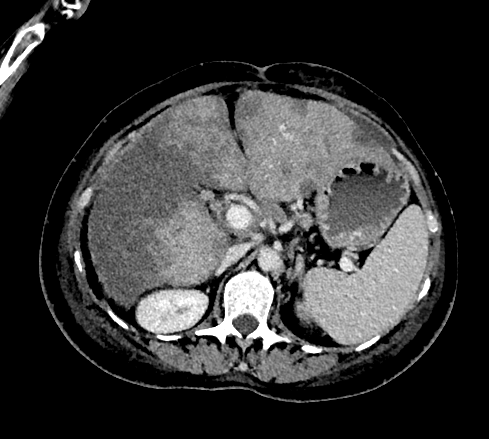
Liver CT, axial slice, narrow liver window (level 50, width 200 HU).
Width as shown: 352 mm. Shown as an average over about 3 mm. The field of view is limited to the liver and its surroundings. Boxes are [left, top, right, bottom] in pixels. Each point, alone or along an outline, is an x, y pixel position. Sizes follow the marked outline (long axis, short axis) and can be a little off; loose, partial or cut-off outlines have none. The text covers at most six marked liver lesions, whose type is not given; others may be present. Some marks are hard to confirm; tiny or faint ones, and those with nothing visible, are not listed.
At least four marked liver lesions are seen on this slice. (1) Lobulated hypoattenuating lesion, 128 by 63 mm overall, mainly in the right lobe, abutting the liver capsule, outline 158,127 164,148 191,147 191,160 199,175 189,184 189,196 174,213 154,226 170,264 157,279 122,300 107,290 97,269 90,242 91,217 110,167. (2) Hypoattenuating lesion in the left lobe, at (363, 137). (3) 12 by 11 mm hypoattenuating focal lesion in the left hepatic lobe, subcapsular, outline 305,180 311,180 315,184 315,190 307,195 302,194 299,189 300,184. (4) Hypoattenuating lesion in the left lobe, at (250, 108). Lesion 1's attenuation is about 25 HU; the adjacent liver is about 55 HU. It could be a cluster of lesions or two adjacent lesions that have merged.